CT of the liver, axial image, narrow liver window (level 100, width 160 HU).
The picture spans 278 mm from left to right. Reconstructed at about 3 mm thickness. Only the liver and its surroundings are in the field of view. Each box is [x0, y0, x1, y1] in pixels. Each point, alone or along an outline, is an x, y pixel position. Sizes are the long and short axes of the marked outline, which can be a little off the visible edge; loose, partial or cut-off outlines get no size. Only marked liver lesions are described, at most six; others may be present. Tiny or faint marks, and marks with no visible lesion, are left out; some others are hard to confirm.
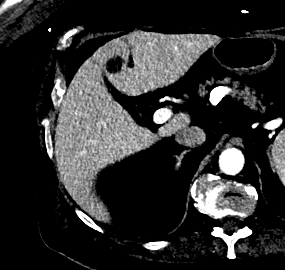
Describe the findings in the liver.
Round hypoattenuating focal lesion in the right liver lobe, anteriorly. It is larger on the slices above.
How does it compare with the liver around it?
Its margin is well defined.
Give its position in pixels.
Position: (114, 65).